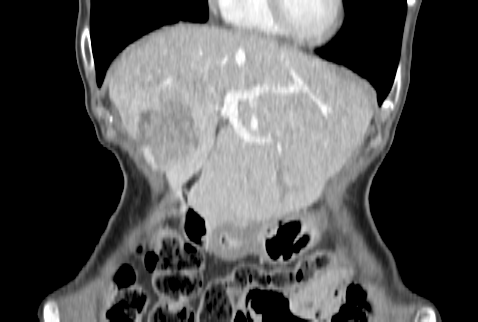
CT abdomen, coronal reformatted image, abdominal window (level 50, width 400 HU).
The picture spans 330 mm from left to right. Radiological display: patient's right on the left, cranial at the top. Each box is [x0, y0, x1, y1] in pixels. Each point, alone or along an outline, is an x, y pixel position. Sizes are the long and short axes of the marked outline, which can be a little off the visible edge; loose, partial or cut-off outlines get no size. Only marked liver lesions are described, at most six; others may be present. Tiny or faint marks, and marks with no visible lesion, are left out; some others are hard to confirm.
On this image: A rounded hypoattenuating mass is seen in the liver; it measures about 47 x 45 mm on this plane. Its attenuation is about 100 HU; the adjacent liver is about 145 HU. Its outline runs through 164,102 182,102 189,107 199,133 199,141 188,159 169,161 168,164 155,164 147,148 142,147 137,141 135,128 140,118 140,113 143,110 149,110 150,107 159,107.
Summary: Rounded hypoattenuating mass, 4.7 cm, in the liver.